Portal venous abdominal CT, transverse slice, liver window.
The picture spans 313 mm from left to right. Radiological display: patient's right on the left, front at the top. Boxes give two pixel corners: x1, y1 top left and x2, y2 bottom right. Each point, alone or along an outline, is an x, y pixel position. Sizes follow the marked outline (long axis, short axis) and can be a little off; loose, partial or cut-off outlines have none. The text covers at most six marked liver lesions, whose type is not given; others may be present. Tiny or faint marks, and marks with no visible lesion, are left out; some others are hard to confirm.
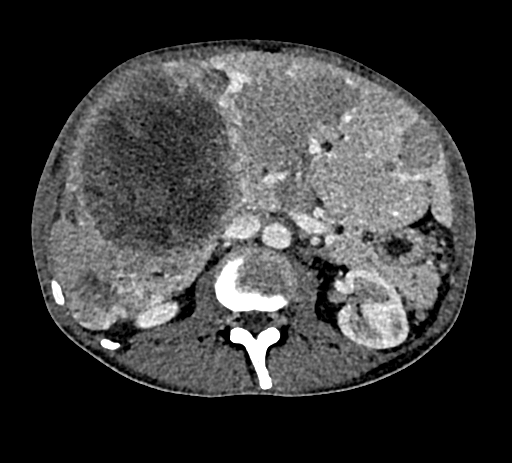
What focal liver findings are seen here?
This slice shows five marked areas, which belong to three liver lesions. (1a) Hypoattenuating part, 129 x 92 mm, in the liver, within x1=80 y1=66 x2=234 y2=273. (1b) 77 x 58 mm hypoattenuating part in the left hepatic lobe, within x1=235 y1=72 x2=359 y2=165. (2) Hypoattenuating mass lesion, in the right liver lobe, at (96, 294). (3) 30 x 22 mm oval hypoattenuating mass in the left hepatic lobe, within x1=399 y1=122 x2=434 y2=171. (1c) Hypoattenuating part, in the liver, at (289, 195).
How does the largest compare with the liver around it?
Part 1a measures about 45 HU against about 100 HU in the liver around it. It is partially enhancing, ranging from about 20 to 75 HU.